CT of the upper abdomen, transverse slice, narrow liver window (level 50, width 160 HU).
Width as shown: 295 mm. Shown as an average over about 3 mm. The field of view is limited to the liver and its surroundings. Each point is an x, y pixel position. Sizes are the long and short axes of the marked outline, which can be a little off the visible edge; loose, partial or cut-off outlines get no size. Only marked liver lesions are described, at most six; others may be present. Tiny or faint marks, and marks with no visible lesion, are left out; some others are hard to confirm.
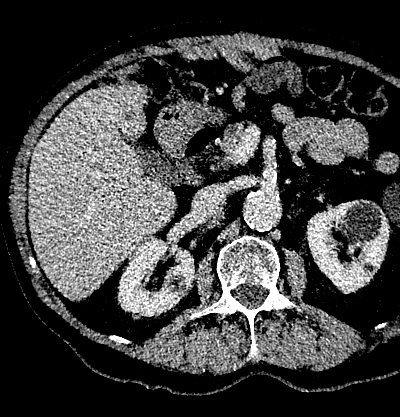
Ovoid hypoattenuating lesion in the right lobe, anteriorly, about 1.0 x 0.7 cm. It measures about 45 HU against about 70 HU in the liver around it. Location on the image: (132, 114).